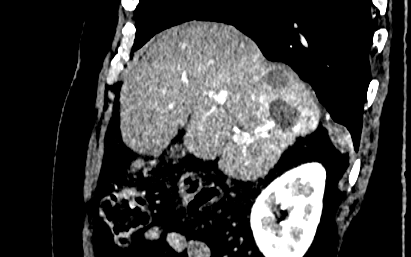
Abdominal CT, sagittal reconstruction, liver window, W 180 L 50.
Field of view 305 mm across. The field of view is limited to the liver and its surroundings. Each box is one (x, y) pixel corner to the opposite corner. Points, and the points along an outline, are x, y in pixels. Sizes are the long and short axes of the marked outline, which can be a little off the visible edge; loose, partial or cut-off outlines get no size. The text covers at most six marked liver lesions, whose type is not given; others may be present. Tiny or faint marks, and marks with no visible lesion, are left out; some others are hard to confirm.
FINDINGS: This plane shows two marked areas that join into one lesion outside it. (1a) Rounded hypoattenuating part, 25 x 21 mm, in the right liver lobe, within (270, 98) to (299, 130). (1b) 19 x 17 mm round hypoattenuating part in the right lobe, subcapsular, within (266, 65) to (288, 89). Part 1a's attenuation is about 30 HU; the adjacent liver is about 95 HU. It is well defined.